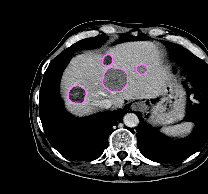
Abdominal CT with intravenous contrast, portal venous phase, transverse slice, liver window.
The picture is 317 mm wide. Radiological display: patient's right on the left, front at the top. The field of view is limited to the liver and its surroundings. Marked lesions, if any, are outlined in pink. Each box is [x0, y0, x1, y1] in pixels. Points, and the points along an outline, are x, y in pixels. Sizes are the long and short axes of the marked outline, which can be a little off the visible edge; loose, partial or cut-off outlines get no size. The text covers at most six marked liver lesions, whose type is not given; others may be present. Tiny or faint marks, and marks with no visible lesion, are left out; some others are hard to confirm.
Description: Four marked liver lesions are seen on this slice. (1) Hypoattenuating lesion, 38 by 37 mm, mainly in the left lobe, at (114, 79). (2) 27 by 26 mm hypoattenuating focal lesion mainly in the right lobe, at (77, 94). (3) 17 by 14 mm hypoattenuating focal lesion in the left hepatic lobe, at (107, 60). (4) Round hypoattenuating lesion, 15 by 14 mm, in the left lobe, at (141, 69). Lesion 1 measures about 65 HU against about 95 HU in the liver around it.
IMPRESSION: Four liver lesions in both lobes, the largest 3.8 cm on this slice. All are hypoattenuating to the liver.